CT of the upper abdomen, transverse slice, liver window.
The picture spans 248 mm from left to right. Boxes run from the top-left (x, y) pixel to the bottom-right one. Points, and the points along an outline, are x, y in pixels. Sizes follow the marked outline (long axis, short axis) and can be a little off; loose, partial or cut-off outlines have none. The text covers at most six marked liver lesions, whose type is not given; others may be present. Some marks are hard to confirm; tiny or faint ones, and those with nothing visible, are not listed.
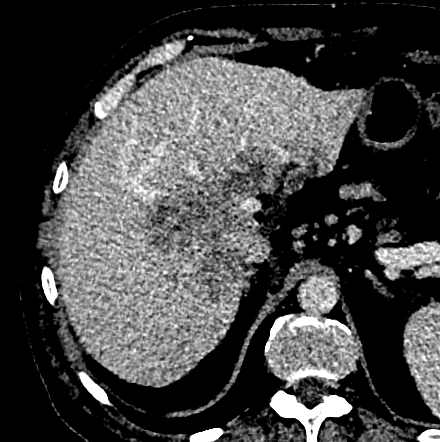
This slice shows a large hypoattenuating mass lesion in the liver. It is hypoattenuating to the liver parenchyma by about 25 HU (70 versus 95 HU). Its attenuation is heterogeneous, from about 30 to 100 HU. It may consist of adjoining lesions. Position: (194, 221).